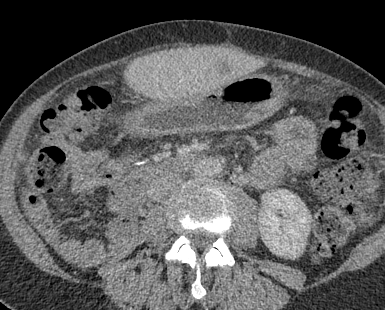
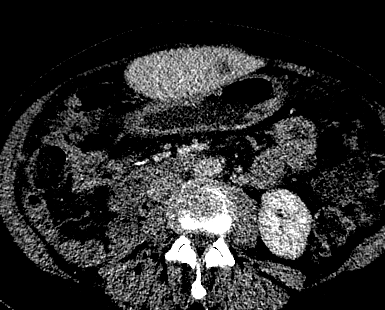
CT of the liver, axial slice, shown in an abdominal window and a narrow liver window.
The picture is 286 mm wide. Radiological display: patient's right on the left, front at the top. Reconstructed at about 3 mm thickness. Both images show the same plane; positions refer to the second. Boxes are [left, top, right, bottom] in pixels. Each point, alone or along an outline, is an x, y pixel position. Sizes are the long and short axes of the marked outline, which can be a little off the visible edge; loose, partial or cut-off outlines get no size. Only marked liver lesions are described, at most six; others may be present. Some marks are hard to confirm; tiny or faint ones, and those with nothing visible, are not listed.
Findings: This slice shows a rounded hypoattenuating lesion in the liver, about 1.2 x 1.2 cm. It is hypoattenuating to the liver parenchyma by about 35 HU (50 versus 85 HU). Outline: 221,60 226,60 231,67 229,73 224,75 219,74 216,70 216,64.
Summary: Rounded hypoattenuating lesion in the liver, up to 1.2 cm here.